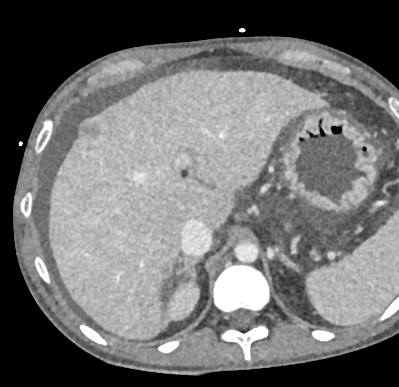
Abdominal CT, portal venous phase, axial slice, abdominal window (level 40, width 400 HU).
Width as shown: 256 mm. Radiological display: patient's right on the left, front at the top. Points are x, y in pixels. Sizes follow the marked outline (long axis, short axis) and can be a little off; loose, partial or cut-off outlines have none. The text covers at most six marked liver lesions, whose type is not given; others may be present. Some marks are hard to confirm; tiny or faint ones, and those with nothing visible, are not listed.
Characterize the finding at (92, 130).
Rounded hypoattenuating focal lesion in the right hepatic lobe, anteriorly, about 12 x 10 mm. It measures about 80 HU against about 120 HU in the liver around it.
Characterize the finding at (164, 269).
Hypoattenuating lesion in the right liver lobe, toward the back, about 4 mm. At this size it is too small to characterize.